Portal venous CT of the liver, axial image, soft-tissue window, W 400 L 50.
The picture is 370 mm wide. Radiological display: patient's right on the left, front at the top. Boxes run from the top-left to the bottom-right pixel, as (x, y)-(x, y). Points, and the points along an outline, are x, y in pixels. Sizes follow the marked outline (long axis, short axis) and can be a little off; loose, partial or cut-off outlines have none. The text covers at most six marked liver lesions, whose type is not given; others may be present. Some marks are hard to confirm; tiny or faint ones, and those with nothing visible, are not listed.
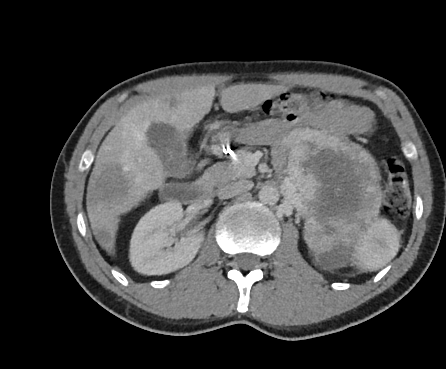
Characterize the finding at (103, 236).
Rounded hypoattenuating lesion in the right lobe, subcapsular, about 14 x 12 mm. It measures about 40 HU against about 75 HU in the liver around it.
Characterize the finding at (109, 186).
Poorly enhancing, hypoattenuating mass lesion in the right liver lobe, abutting the liver capsule, about 42 x 34 mm. Its attenuation is about 50 HU; the adjacent liver is about 85 HU.
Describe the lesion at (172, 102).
Rounded hypoattenuating, poorly enhancing focal lesion in the liver, about 11 x 10 mm. It is hypoattenuating to the liver parenchyma by about 40 HU (50 versus 90 HU).